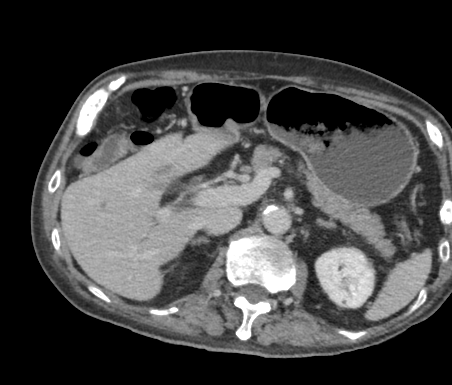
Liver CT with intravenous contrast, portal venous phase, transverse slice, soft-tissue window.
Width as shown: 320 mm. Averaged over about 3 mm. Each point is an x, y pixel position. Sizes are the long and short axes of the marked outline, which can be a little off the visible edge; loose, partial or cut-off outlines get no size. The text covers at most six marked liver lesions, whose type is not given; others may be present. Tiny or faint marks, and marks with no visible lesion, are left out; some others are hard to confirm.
Hypoattenuating lesion in the right lobe, about 0.5 cm. It is too small to characterize. It lies at (103, 204).